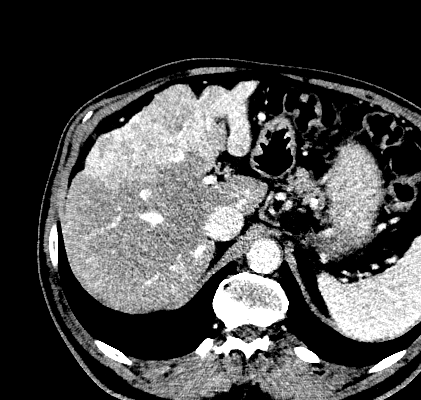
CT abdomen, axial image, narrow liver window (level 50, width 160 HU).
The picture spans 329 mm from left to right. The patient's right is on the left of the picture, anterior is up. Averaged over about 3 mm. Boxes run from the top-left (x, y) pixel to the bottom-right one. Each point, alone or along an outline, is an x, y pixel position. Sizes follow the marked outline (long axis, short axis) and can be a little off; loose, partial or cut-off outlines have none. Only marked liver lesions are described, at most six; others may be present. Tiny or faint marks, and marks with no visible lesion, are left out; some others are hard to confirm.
{"findings": "Ovoid lesion in the left hepatic lobe, about 1.8 x 1.3 cm.", "position": "Its edge follows 213,125 221,127 222,136 218,144 214,147 211,147 207,142 206,132.", "impression": "Ovoid lesion in the left hepatic lobe, 1.8 cm on this slice."}